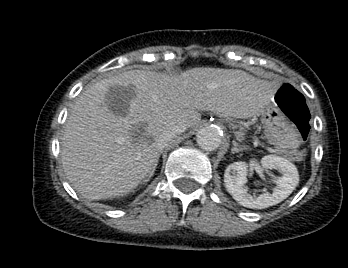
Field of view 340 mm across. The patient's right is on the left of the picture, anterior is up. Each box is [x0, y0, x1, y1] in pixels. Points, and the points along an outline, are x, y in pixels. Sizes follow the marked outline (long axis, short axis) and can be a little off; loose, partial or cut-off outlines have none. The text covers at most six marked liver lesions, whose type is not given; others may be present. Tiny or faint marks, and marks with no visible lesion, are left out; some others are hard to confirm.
CT abdomen with intravenous contrast, portal venous phase, axial slice, abdominal window (level 60, width 360 HU).
- Findings: Two focal liver lesions are marked on this slice. (1) 37 by 34 mm round hypoattenuating lesion mostly in the right hepatic lobe, within [101, 84, 136, 117]. (2) Rounded poorly enhancing, hypoattenuating focal lesion, 27 by 25 mm, mostly in the right hepatic lobe, within [129, 122, 154, 146].
- Appearance: Lesion 1's attenuation is about 35 HU; the adjacent liver is about 90 HU. Its margin is well defined.
- Impression: Two liver lesions in the right lobe, the largest 3.7 cm on this slice.